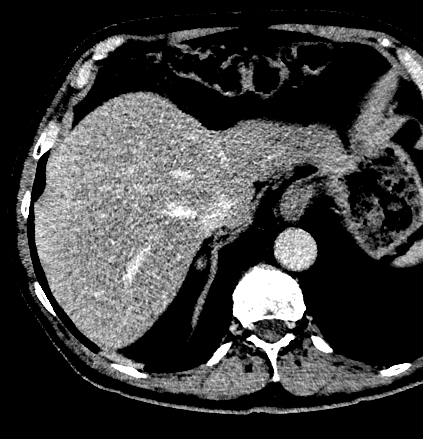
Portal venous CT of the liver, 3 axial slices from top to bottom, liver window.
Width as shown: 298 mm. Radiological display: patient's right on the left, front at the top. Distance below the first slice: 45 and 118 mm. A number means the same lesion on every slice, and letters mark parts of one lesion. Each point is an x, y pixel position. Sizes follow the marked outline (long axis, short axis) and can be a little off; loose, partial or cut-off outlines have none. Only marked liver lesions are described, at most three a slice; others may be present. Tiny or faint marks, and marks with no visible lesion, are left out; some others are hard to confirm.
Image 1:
No marked lesion here. Liver attenuation is about 75 HU.
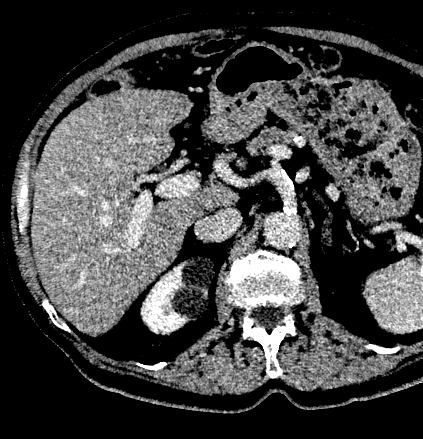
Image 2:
No marked lesion here. Liver attenuation is about 70 HU.
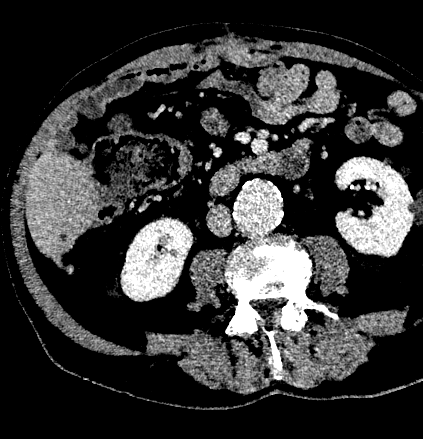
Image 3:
(1) This slice shows a hypoattenuating lesion in the right lobe, about 0.6 cm. It is too small to characterize. It lies at (63, 237).
Impression: The scan holds one marked liver lesion in the right lobe.